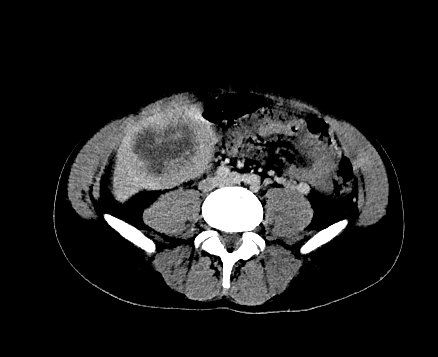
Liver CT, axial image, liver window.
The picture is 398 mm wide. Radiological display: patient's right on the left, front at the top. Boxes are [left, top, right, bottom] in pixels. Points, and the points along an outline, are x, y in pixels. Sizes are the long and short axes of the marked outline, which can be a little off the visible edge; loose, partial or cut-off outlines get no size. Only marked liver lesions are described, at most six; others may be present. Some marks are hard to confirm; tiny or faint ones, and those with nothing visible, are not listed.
This slice shows a large hypoattenuating mass mostly in the right hepatic lobe. It measures about 35 HU against about 75 HU in the liver around it. Position: (158, 148).